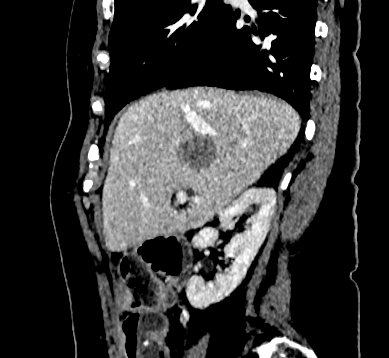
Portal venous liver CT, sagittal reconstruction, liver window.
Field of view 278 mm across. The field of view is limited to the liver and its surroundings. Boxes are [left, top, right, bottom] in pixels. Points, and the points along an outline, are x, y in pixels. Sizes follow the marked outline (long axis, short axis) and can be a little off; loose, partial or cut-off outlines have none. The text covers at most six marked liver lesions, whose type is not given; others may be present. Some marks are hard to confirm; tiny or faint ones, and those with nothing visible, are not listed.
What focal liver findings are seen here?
This plane shows a rounded poorly enhancing, hypoattenuating lesion in the right lobe, about 28 by 26 mm.
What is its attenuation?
It measures about 60 HU against about 105 HU in the liver around it.
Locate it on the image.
It lies within [177, 134, 215, 170].